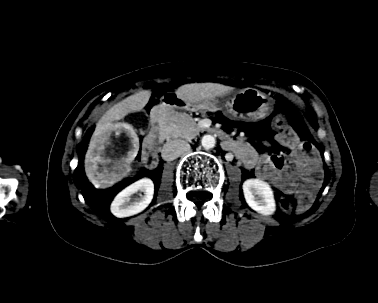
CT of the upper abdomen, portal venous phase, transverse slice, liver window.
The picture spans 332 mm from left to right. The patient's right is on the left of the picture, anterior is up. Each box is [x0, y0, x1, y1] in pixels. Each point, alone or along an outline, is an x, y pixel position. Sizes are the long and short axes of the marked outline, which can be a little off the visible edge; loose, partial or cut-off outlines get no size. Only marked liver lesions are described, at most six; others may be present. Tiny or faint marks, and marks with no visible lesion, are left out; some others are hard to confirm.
On this image: There is a hypoattenuating mass in the right hepatic lobe, measuring about 49 x 38 mm. Its attenuation is about 80 HU; the adjacent liver is about 110 HU. It enhances only in part, measuring from about 25 to 115 HU. It lies within [94, 124, 138, 178].
Conclusion: Hypoattenuating mass in the right hepatic lobe, up to 4.9 cm here.